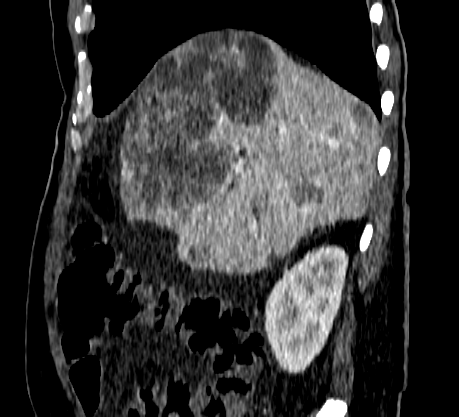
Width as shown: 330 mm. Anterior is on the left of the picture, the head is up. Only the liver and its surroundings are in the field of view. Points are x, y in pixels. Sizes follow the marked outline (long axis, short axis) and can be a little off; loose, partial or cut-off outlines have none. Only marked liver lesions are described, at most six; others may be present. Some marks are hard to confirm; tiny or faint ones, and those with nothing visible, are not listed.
CT of the liver, portal venous phase, sagittal reconstruction, liver window, W 200 L 90.
This plane shows five marked liver lesions. (1) Large lobulated hypoattenuating lesion in the liver, subcapsular, at (173, 162). (2) 28 by 24 mm rounded hypoattenuating lesion in the right lobe, posteriorly, at (307, 189). (3) 18 by 14 mm ovoid hypoattenuating lesion in the right lobe, toward the back, abutting the liver capsule, at (361, 114). (4) Hypoattenuating lesion in the right lobe, at (197, 254). (5) Hypoattenuating lesion, in the right lobe, toward the back, at (332, 131). Only its margin lies in this plane. Lesion 1 is hypoattenuating to the liver parenchyma by about 50 HU (50 versus 100 HU). It enhances only in part, measuring from about 30 to 85 HU. Its outline is notched, as when neighboring lesions touch.